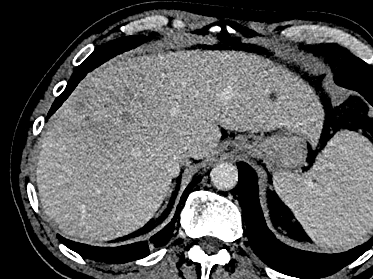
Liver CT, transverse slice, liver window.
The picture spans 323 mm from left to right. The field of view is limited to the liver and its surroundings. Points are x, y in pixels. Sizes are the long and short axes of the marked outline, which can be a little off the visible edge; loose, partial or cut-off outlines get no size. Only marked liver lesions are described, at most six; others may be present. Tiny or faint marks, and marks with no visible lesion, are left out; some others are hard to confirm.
- Findings: This slice shows three marked liver lesions. (1) Hypoattenuating lesion in the right hepatic lobe, at (80, 105). This slice passes near its upper end. (2) Round hypoattenuating focal lesion, 1.0 x 0.9 cm, in the right hepatic lobe, at (126, 116). (3) 0.8 cm hypoattenuating lesion in the left hepatic lobe, at (273, 95).
- Appearance: Lesion 1 is hypoattenuating to the liver parenchyma by about 20 HU (65 versus 85 HU).
- Impression: Three liver lesions in both lobes on this slice. All are hypoattenuating to the liver.